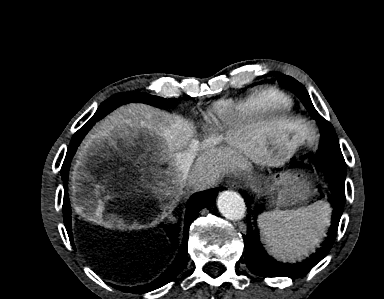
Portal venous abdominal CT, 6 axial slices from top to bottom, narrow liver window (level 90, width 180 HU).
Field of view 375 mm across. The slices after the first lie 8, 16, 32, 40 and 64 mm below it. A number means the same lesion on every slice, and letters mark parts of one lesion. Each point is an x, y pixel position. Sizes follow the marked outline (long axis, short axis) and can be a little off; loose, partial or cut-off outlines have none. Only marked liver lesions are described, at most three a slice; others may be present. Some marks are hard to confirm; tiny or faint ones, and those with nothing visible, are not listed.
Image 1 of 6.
This slice shows at least three marked areas, which belong to at least two liver lesions. (1) 126 x 98 mm hypoattenuating lesion mostly in the right hepatic lobe, at (130, 177). (2a) Faintly hypoattenuating part, in the left liver lobe, at (274, 145). This slice passes near its upper end. (2b) Hypoattenuating part, in the left lobe, at (289, 136). It is larger on the slices below. Lesion 1 is hypoattenuating to the liver parenchyma by about 45 HU (50 versus 95 HU). It enhances only in part, measuring from about 15 to 85 HU.
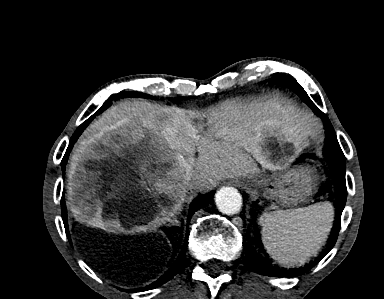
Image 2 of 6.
Three focal liver lesions are marked on this slice. (1) Hypoattenuating mass, 131 x 103 mm, mainly in the right lobe, at (130, 178). (2) 41 x 31 mm poorly enhancing, hypoattenuating lesion in the left lobe, at (276, 148). (3) Hypoattenuating lesion in the left lobe, at (197, 121). This slice passes near its upper end. Lesion 1 measures about 55 HU against about 95 HU in the liver around it. It enhances only in part, measuring from about 20 to 90 HU.
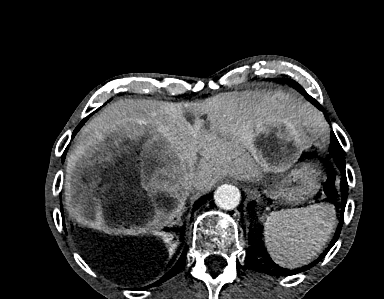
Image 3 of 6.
At least three marked liver lesions are seen on this slice. (1) Rounded hypoattenuating mass, 116 x 106 mm, mostly in the right hepatic lobe, at (131, 180). (2) 46 x 37 mm hypoattenuating, poorly enhancing lesion in the left lobe, at (274, 143). (3) Hypoattenuating lesion in the left hepatic lobe, at (194, 116). Lesion 1 is hypoattenuating to the liver parenchyma by about 40 HU (55 versus 95 HU). It is partially enhancing, ranging from about 20 to 90 HU.
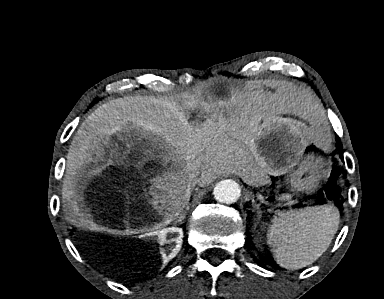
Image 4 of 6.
This slice shows four marked liver lesions. (1) Round hypoattenuating mass lesion, 117 x 103 mm, mostly in the right hepatic lobe, at (134, 178). (2) 48 x 46 mm hypoattenuating mass in the left hepatic lobe, at (280, 148). (4) Ovoid hypoattenuating, poorly enhancing lesion in the left hepatic lobe, at (218, 89). It is larger on the slices below. Lesion 1 measures about 50 HU against about 95 HU in the liver around it. It is partially enhancing, ranging from about 15 to 90 HU.
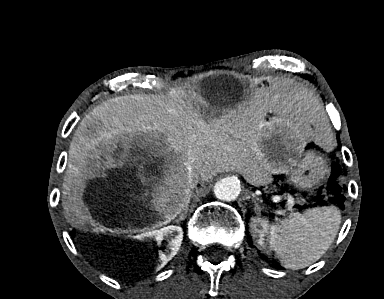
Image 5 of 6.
There are four marked areas on this slice; they are parts of three liver lesions. (1a) 117 x 96 mm hypoattenuating part mainly in the right lobe, at (132, 181). (4) Large hypoattenuating, poorly enhancing mass lesion, in the left hepatic lobe, at (214, 93). It is larger on the slices below. (2) Round hypoattenuating mass, 43 x 40 mm, in the left lobe, at (280, 147). Part 1a's attenuation is about 55 HU; the adjacent liver is about 100 HU. It is partially enhancing, ranging from about 20 to 90 HU.
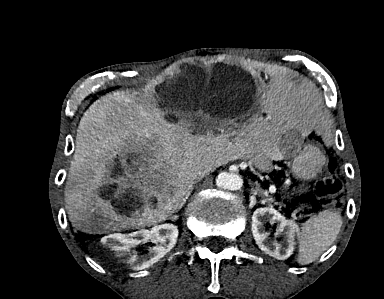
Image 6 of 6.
Three marked liver lesions are seen on this slice. (4) 105 x 74 mm ovoid poorly enhancing, hypoattenuating lesion mostly in the left hepatic lobe, at (204, 97). (1) Hypoattenuating mass, 83 x 74 mm, mainly in the right lobe, at (139, 176). (2) Hypoattenuating lesion, in the left liver lobe, at (290, 141). It is larger on the slices above. Lesion 4 measures about 35 HU against about 95 HU in the liver around it.
Summary: These slices show four marked liver lesions in both lobes. The largest has a longest axial diameter of 131 mm over all slices, spans 108 mm from top to bottom and holds about 680 mL.